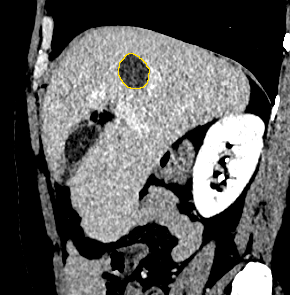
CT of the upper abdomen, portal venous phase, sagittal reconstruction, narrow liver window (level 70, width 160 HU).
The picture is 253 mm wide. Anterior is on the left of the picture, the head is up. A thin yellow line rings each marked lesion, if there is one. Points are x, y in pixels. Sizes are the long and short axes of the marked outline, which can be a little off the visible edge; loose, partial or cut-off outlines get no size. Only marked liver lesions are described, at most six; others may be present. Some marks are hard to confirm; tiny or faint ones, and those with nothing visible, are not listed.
FINDINGS: There is a round hypoattenuating mass lesion in the right lobe, measuring about 3.0 x 2.6 cm. It is hypoattenuating to the liver parenchyma by about 75 HU (30 versus 105 HU). Its margin is well defined.
Summary: Round hypoattenuating mass lesion, 3.0 cm, in the right lobe.